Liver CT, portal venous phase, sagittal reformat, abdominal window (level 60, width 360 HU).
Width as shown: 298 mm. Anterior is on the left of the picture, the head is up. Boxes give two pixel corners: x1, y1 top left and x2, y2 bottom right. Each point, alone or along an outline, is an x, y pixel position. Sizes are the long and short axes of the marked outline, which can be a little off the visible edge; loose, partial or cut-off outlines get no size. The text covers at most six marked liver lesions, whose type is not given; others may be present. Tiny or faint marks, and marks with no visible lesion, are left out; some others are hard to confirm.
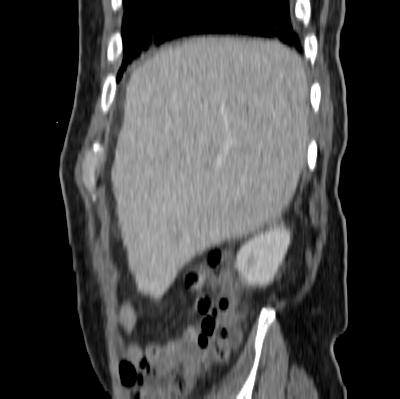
This plane shows a hypoattenuating lesion in the right liver lobe. It measures about 80 HU against about 105 HU in the liver around it. Location on the image: (176, 236).